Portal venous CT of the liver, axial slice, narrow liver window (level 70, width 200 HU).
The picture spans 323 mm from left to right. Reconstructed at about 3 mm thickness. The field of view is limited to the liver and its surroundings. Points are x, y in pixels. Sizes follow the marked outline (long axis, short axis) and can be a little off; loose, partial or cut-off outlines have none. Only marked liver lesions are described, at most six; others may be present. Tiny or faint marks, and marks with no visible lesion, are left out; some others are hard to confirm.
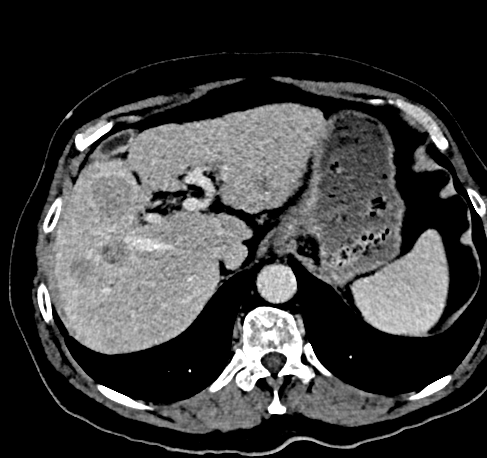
Description: This slice shows four marked liver lesions. (1) 29 by 26 mm round hypoattenuating focal lesion in the right hepatic lobe, at (112, 195). (2) Hypoattenuating lesion, 18 by 15 mm, in the right hepatic lobe, at (115, 252). (3) Hypoattenuating lesion, 10 by 10 mm, in the left lobe, at (262, 184). (4) Hypoattenuating lesion in the right lobe, at (79, 266). This slice passes near its lower end. Lesion 1 measures about 80 HU against about 100 HU in the liver around it.
IMPRESSION: Multiple liver lesions in both lobes, up to 2.9 cm here. All are hypoattenuating to the liver.